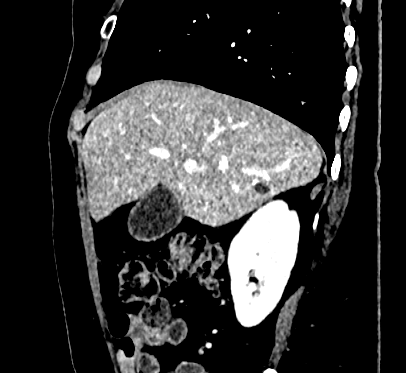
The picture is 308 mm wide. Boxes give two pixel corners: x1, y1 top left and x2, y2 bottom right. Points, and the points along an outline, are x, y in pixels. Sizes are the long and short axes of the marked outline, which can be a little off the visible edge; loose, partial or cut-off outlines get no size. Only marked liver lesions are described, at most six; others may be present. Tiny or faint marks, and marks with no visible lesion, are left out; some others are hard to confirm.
Portal venous liver CT, sagittal reconstruction, narrow liver window (level 70, width 180 HU).
Description: Rounded hypoattenuating focal lesion in the right lobe, posteriorly, about 11 by 9 mm. Its attenuation is about 20 HU; the adjacent liver is about 100 HU. It is well defined. Outline: 258,182 265,183 268,187 267,192 257,192 255,186.
IMPRESSION: Rounded hypoattenuating focal lesion in the right lobe, up to 1.1 cm here.